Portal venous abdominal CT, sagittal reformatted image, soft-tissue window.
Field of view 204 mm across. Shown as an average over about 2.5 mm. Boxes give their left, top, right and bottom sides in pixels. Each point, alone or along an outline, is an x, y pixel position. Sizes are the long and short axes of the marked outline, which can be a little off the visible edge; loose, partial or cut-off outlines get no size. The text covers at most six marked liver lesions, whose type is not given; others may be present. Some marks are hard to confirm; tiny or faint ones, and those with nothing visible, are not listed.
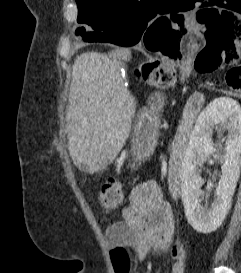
There is a hypoattenuating lesion in the liver, measuring about 8 by 6 mm. Its edge follows (80, 164) (86, 164) (88, 169) (87, 170) (81, 169).